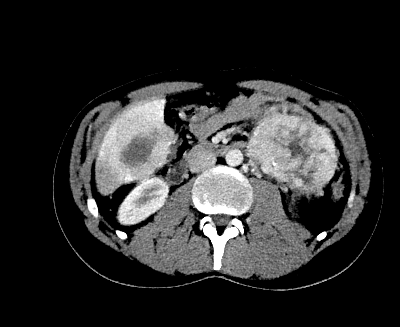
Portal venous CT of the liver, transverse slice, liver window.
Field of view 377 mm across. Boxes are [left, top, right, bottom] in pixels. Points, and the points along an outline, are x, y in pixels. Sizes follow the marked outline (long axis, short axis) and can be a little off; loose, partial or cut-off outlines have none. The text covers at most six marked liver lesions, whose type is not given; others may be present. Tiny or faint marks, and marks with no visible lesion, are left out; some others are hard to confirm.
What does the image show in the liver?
Lesion in the right hepatic lobe, about 44 by 26 mm.
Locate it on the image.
Outline: 154,130 158,133 159,136 152,149 150,159 147,162 134,167 128,166 125,164 120,158 121,151 123,148 134,137 139,135 147,135.